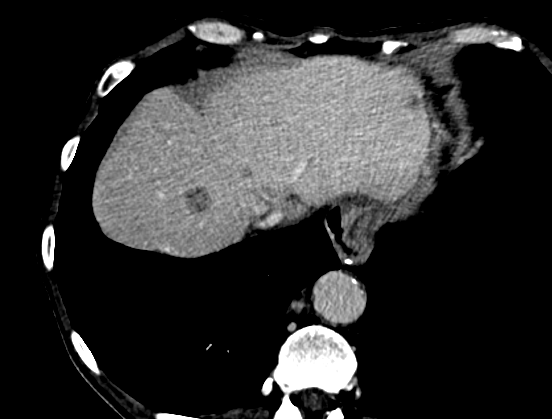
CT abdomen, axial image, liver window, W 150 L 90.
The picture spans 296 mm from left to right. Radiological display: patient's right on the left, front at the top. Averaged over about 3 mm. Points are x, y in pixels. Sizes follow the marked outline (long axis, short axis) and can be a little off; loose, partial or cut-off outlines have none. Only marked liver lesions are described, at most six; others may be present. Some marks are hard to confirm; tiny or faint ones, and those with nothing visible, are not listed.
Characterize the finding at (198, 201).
Rounded hypoattenuating lesion in the liver, about 1.5 x 1.4 cm. It is hypoattenuating to the liver parenchyma by about 30 HU (70 versus 100 HU).
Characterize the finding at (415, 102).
Hypoattenuating lesion in the left lobe. It is larger on the slices below.